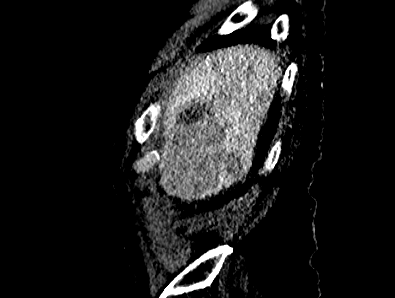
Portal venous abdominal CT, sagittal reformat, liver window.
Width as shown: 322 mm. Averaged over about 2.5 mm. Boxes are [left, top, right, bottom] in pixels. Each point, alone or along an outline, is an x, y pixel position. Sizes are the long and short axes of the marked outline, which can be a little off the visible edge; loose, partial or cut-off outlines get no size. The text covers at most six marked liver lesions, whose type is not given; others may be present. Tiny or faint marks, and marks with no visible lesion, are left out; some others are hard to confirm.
FINDINGS: Large lobulated hypoattenuating lesion in the right lobe. Its attenuation is about 85 HU; the adjacent liver is about 110 HU. It could be a cluster of lesions or two adjacent lesions that have merged. It lies at (193, 159).
Conclusion: Large lobulated hypoattenuating lesion in the right lobe on this plane.